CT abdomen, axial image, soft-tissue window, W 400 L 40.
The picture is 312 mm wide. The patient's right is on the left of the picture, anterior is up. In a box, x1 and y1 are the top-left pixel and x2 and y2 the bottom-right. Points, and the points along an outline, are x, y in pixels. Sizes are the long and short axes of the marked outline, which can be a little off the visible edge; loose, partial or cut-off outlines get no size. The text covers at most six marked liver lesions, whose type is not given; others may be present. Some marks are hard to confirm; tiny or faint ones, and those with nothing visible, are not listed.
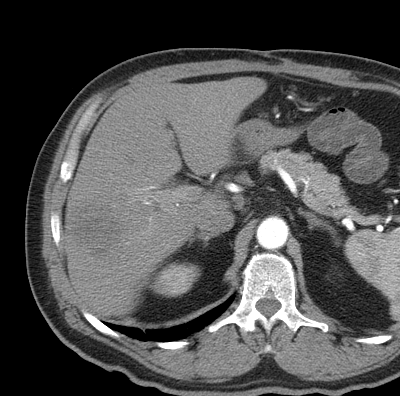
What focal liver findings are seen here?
There is a hypoattenuating lesion in the right liver lobe, measuring about 46 x 40 mm.
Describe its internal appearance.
It is hypoattenuating to the liver parenchyma by about 20 HU (40 versus 60 HU).
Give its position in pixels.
It lies within x1=69 y1=200 x2=121 y2=257.